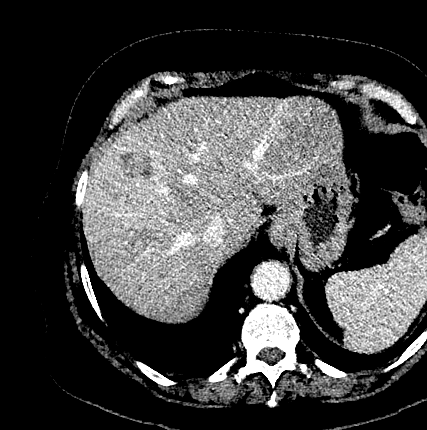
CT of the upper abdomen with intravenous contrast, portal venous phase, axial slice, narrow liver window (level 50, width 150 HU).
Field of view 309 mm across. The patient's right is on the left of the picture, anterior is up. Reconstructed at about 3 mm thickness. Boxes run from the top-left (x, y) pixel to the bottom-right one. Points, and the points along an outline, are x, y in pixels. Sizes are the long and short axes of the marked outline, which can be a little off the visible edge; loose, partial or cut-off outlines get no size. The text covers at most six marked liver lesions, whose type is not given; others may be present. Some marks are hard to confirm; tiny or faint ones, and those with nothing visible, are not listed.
On this image: There is an oval hypoattenuating focal lesion mostly in the right hepatic lobe, measuring about 26 x 19 mm. Its attenuation is about 60 HU; the adjacent liver is about 85 HU. Its edge follows 125,153 143,154 148,156 153,169 152,174 147,178 131,177 126,175 121,166 121,156.
Impression: Oval hypoattenuating focal lesion, 2.6 cm, mostly in the right hepatic lobe.